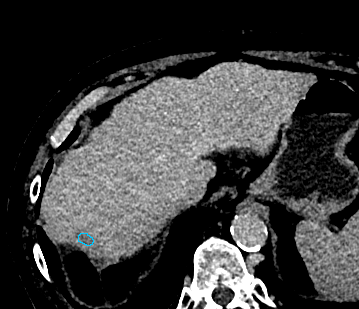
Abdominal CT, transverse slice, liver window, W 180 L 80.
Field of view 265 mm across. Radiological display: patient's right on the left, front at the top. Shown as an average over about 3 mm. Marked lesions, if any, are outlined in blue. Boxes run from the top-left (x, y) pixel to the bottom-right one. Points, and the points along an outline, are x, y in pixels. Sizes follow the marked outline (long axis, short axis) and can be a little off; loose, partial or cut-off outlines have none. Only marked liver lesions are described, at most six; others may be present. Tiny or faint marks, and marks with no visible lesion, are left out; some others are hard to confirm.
An ovoid hypoattenuating lesion is seen in the right liver lobe, toward the back; it measures about 1.1 x 0.7 cm on this slice. It is hypoattenuating to the liver parenchyma by about 20 HU (65 versus 85 HU).